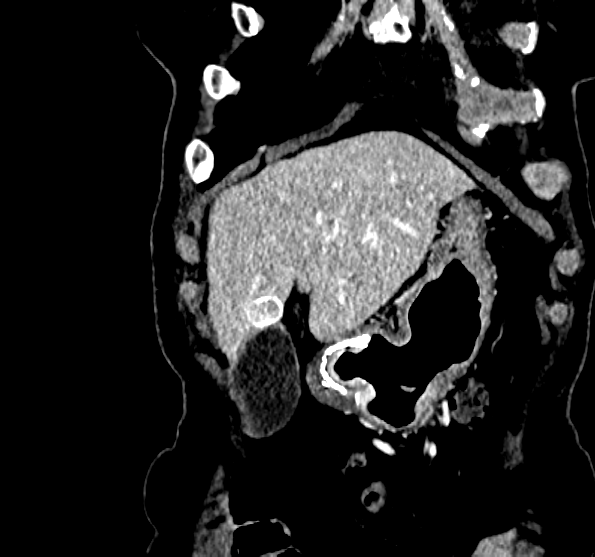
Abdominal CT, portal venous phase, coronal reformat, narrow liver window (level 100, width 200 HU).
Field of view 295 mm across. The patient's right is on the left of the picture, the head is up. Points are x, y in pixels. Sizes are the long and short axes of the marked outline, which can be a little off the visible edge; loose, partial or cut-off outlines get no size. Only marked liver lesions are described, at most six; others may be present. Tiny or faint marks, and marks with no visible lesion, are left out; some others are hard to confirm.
Findings: This plane shows a round hyperattenuating focal lesion in the liver, about 15 x 14 mm. It measures about 155 HU against about 135 HU in the liver around it.
IMPRESSION: Round hyperattenuating focal lesion in the liver, 1.5 cm on this plane.